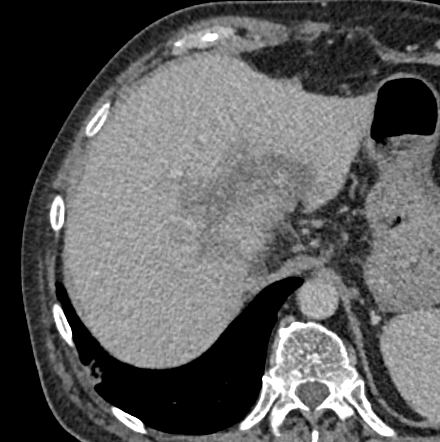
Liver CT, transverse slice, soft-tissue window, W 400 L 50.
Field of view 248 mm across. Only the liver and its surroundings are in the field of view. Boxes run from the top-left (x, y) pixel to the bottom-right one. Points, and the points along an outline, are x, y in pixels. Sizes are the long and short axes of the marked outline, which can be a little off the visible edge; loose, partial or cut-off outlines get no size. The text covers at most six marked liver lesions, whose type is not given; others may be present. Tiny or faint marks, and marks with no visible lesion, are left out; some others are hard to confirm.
There is a large lobulated hypoattenuating lesion in the liver. It is hypoattenuating to the liver parenchyma by about 35 HU (60 versus 95 HU). It is heterogeneous, ranging from about 30 to 100 HU. It may consist of adjoining lesions. It lies at (252, 185).